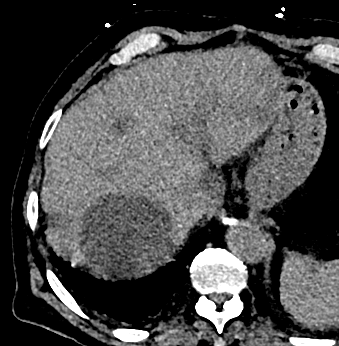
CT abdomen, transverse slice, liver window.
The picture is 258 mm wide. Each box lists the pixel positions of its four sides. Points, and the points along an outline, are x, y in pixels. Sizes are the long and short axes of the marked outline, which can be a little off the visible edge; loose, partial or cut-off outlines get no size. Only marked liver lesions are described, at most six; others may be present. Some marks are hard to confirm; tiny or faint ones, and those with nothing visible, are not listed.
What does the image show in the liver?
This slice shows at least four marked liver lesions. (1) Round focal lesion, 73 by 68 mm, in the right hepatic lobe, subcapsular, outline (109, 194) (144, 196) (154, 199) (165, 208) (169, 216) (169, 237) (173, 247) (170, 255) (134, 277) (114, 279) (106, 276) (90, 265) (80, 246) (79, 234) (82, 224) (82, 218) (85, 211) (99, 197). (2) Lesion in the left liver lobe, at (263, 114). This slice passes near its lower end. (3) 18 by 17 mm round lesion in the liver, abutting the liver capsule, outline (208, 169) (215, 172) (220, 177) (221, 186) (217, 190) (206, 191) (202, 189) (199, 184) (199, 180) (203, 172). (4) 16 by 13 mm round lesion in the liver, outline (121, 116) (125, 116) (129, 119) (129, 125) (124, 133) (117, 134) (111, 129) (111, 124) (117, 117).